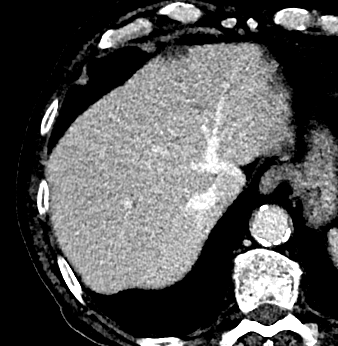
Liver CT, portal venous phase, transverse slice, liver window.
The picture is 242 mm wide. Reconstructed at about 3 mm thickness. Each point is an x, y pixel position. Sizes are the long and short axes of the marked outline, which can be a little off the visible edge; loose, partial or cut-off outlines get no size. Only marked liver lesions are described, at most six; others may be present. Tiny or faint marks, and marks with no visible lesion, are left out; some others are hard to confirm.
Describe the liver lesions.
There is a hypoattenuating focal lesion in the liver, measuring about 18 by 9 mm.
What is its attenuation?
It is hypoattenuating to the liver parenchyma by about 60 HU (15 versus 75 HU). It is well circumscribed.